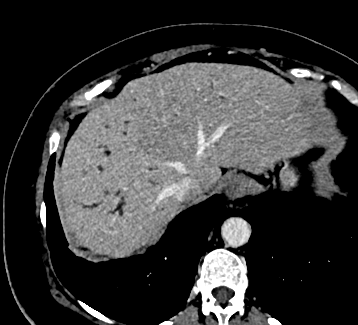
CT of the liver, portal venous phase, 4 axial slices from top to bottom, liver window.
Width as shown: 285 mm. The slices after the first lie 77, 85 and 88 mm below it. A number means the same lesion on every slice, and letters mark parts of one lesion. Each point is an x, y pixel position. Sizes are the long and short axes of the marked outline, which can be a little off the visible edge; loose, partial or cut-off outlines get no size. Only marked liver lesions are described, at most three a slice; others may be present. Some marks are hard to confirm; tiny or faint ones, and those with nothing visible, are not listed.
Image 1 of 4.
No focal liver lesion is marked on this slice. Liver attenuation is about 90 HU.
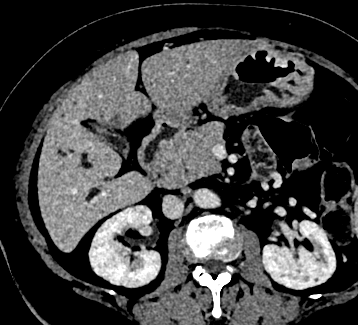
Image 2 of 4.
(1) A round hypoattenuating, poorly enhancing lesion is seen in the right liver lobe; it measures about 10 x 10 mm on this slice. Its attenuation is about 50 HU; the adjacent liver is about 85 HU. Position: (116, 119).
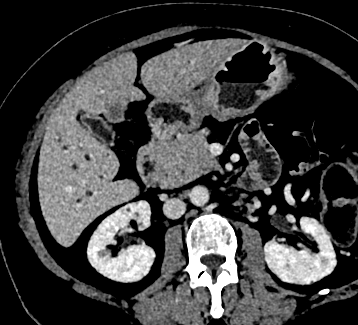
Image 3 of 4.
(1) There is a rounded poorly enhancing, hypoattenuating focal lesion in the liver, subcapsular, measuring about 16 x 14 mm. It measures about 50 HU against about 85 HU in the liver around it.
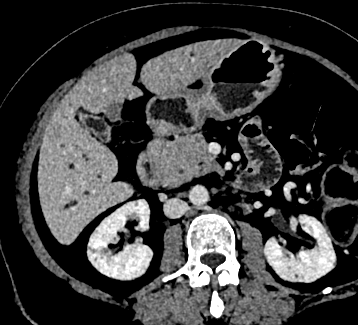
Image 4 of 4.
Two focal liver lesions are marked on this slice. (1) Hypoattenuating, poorly enhancing focal lesion, 14 x 12 mm, in the liver, abutting the liver capsule, at (113, 110). (2) Hypoattenuating lesion, 4 mm, in the left liver lobe, at (192, 54). Lesion 2 is too small to characterize. Lesion 1 is hypoattenuating to the liver parenchyma by about 35 HU (55 versus 90 HU).
Impression: Two liver lesions are marked in the scan. The largest has a longest axial diameter of 16 mm over all slices, spans 18 mm from top to bottom and holds about 1.9 mL.